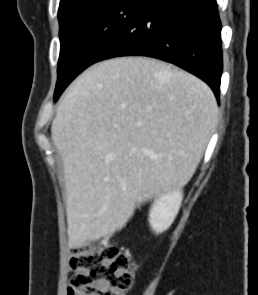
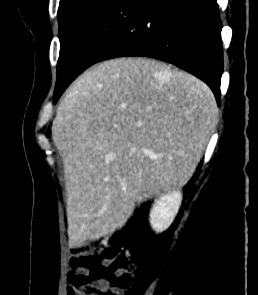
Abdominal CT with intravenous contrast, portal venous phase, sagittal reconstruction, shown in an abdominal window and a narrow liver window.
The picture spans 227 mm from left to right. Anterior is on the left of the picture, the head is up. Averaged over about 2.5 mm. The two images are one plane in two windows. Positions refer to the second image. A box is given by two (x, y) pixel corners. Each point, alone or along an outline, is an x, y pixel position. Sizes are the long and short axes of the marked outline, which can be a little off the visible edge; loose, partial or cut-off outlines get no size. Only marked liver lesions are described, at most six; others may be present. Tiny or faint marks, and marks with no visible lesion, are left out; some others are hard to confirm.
Findings: Hyperattenuating lesion in the right hepatic lobe. It measures about 155 HU against about 120 HU in the liver around it. Location on the image: (165, 76).
Conclusion: Hyperattenuating lesion in the right hepatic lobe.